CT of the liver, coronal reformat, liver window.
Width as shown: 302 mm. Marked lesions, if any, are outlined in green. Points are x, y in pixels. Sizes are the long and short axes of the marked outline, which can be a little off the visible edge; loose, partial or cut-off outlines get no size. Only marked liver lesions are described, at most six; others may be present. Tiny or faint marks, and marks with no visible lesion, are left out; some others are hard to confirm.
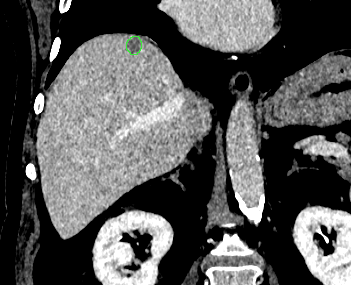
This plane shows a hypoattenuating lesion in the right liver lobe, about 15 by 12 mm. It is hypoattenuating to the liver parenchyma by about 35 HU (75 versus 110 HU).